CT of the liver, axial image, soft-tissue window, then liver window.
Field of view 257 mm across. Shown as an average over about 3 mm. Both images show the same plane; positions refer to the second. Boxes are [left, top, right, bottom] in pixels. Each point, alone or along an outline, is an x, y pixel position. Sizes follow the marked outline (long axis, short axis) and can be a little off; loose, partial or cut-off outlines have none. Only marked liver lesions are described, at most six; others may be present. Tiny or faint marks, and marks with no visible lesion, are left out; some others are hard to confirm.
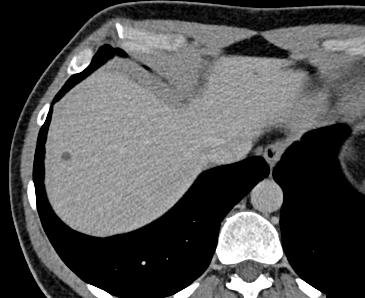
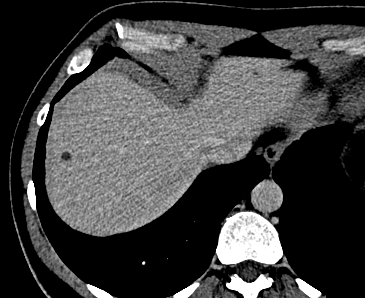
This slice shows a hypoattenuating lesion in the right liver lobe, about 7 mm. At this size it is too small to characterize. Its outline runs through 65,152 70,154 70,158 68,160 63,160 61,157.